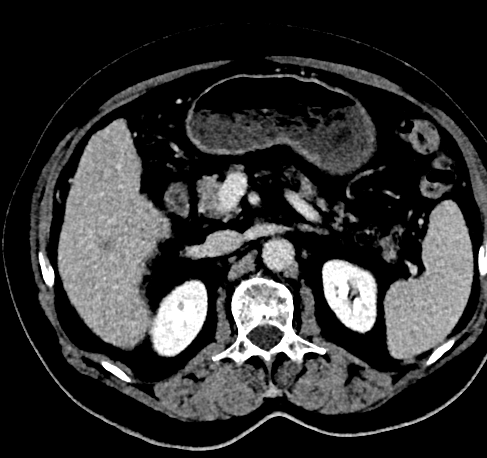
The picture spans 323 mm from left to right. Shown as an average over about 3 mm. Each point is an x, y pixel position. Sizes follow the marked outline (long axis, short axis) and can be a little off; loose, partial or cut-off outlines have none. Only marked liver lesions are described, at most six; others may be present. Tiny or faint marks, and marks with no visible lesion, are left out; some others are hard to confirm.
Liver CT, portal venous phase, transverse slice, narrow liver window (level 70, width 200 HU).
A hypoattenuating lesion is seen in the right hepatic lobe. It is larger on the slices below. It lies at (106, 245).